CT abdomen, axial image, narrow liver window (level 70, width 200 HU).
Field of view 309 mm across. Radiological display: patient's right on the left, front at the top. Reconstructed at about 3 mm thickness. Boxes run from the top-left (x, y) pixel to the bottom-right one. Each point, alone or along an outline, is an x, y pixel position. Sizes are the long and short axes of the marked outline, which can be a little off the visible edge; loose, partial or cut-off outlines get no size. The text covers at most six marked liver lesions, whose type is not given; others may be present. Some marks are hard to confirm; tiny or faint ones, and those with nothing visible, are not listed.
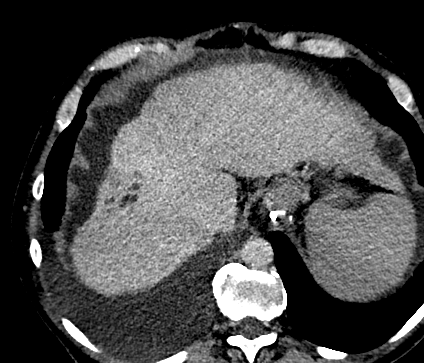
- Findings: Oval faintly hypoattenuating lesion in the right lobe, about 3.7 x 2.8 cm.
- Appearance: Its attenuation is about 80 HU; the adjacent liver is about 95 HU. Its attenuation is heterogeneous, from about 25 to 100 HU.
- Position: Its outline runs through 127,169 136,169 143,175 143,193 132,210 123,214 116,214 110,212 104,206 101,201 101,192 103,187 112,177 119,173 122,173.
- Impression: Oval faintly hypoattenuating lesion in the right lobe, 3.7 cm on this slice.